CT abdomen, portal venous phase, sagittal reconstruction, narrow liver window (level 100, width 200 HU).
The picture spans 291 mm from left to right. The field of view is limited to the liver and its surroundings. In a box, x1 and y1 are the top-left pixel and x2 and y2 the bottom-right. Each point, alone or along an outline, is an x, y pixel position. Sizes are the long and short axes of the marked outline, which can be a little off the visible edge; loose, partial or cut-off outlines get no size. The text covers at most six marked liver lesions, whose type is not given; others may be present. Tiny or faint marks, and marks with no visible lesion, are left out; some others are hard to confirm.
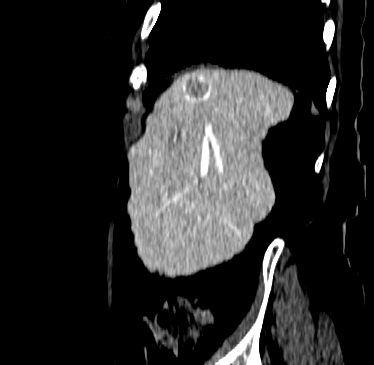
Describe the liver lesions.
A hypoattenuating lesion is seen in the right liver lobe.
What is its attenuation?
Its attenuation is about 105 HU; the adjacent liver is about 130 HU.
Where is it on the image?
It lies at (196, 87).